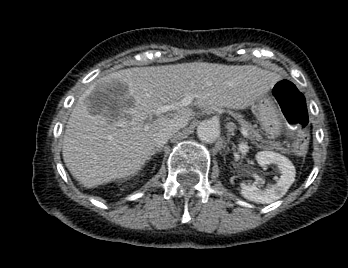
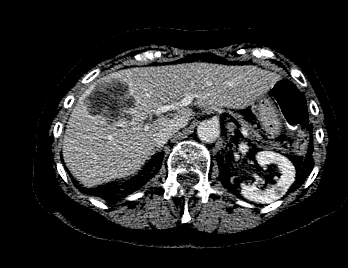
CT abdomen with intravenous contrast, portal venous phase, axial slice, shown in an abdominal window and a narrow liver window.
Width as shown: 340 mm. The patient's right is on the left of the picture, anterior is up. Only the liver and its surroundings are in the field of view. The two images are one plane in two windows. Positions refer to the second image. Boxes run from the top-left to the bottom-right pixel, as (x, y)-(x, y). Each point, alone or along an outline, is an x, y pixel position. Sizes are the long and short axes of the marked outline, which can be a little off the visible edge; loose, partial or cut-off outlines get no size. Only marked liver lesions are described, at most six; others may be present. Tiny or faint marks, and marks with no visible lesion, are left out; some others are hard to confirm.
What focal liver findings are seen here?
There is a hypoattenuating, poorly enhancing lesion mainly in the right lobe, measuring about 50 x 44 mm.
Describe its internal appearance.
Its attenuation is about 40 HU; the adjacent liver is about 90 HU.
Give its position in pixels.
Position: (84, 79)-(134, 123).